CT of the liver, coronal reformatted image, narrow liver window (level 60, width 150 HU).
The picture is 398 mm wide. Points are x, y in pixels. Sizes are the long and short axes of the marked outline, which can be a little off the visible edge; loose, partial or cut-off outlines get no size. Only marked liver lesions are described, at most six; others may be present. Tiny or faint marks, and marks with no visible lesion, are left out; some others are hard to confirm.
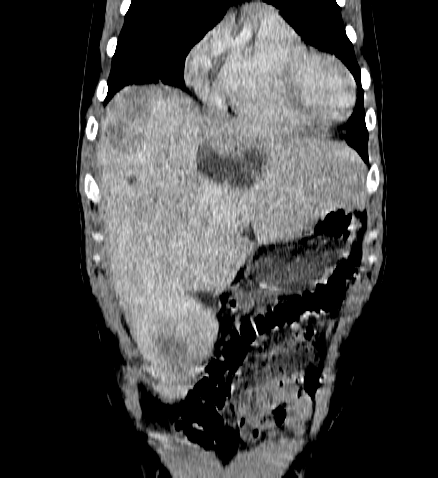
Findings: Four marked liver lesions are seen on this plane. (1) Large hypoattenuating mass lesion in the left liver lobe, at (229, 158). (2) Large lobulated faintly hypoattenuating mass lesion mostly in the right hepatic lobe, at (135, 104). This plane passes near its edge. (3) Oval hypoattenuating lesion in the liver, at (176, 352). Only its margin lies in this plane. (4) 9 mm hypoattenuating lesion in the liver, at (131, 180). At this size, lesion 4 is too small to characterize. Lesion 1 measures about 45 HU against about 80 HU in the liver around it.
IMPRESSION: Four liver lesions in both lobes on this plane. All are hypoattenuating to the liver.